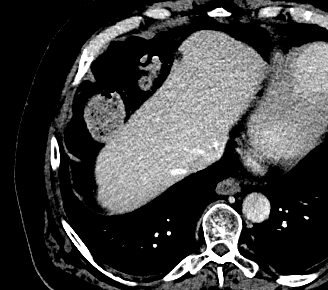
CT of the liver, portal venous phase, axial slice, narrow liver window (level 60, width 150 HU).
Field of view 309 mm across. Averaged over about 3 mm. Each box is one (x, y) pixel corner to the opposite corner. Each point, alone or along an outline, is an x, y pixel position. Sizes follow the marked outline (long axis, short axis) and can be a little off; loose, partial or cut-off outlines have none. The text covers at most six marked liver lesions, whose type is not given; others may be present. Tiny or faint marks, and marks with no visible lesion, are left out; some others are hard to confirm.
Findings: A hypoattenuating focal lesion is seen in the left liver lobe. Its attenuation is about 5 HU; the adjacent liver is about 80 HU. Its margin is well defined. Position: (178, 56).
Impression: Hypoattenuating focal lesion in the left liver lobe.